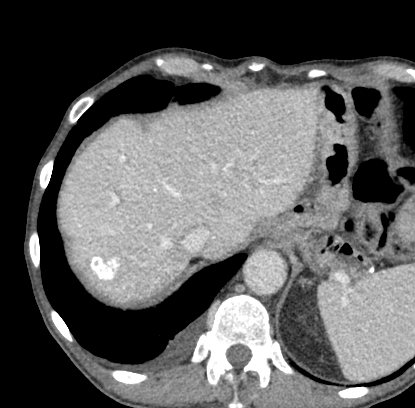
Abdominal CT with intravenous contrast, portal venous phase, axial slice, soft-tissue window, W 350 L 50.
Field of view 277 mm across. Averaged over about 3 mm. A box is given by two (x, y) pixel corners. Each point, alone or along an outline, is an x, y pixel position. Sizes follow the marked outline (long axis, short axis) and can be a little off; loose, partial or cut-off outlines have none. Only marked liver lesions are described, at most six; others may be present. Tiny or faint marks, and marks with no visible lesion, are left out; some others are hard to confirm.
{"findings": "This slice shows a hyperattenuating lesion in the right hepatic lobe, toward the back, about 1.8 x 1.5 cm.", "appearance": "A markedly hyperattenuating focus of over 300 HU lies within it at (108, 274).", "position": "Its bounding box is (91, 257)-(116, 279).", "impression": "Hyperattenuating lesion in the right hepatic lobe, 1.8 cm on this slice."}